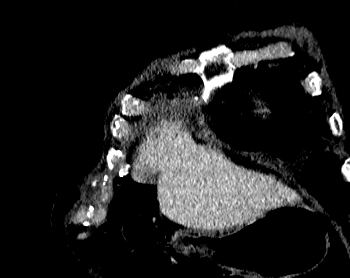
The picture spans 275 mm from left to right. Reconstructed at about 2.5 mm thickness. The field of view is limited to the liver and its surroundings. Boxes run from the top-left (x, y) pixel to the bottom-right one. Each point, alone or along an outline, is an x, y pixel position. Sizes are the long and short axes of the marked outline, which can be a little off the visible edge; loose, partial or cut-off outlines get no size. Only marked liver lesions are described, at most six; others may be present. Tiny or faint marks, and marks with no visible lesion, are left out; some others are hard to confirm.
Abdominal CT with intravenous contrast, portal venous phase, coronal reformat, liver window.
A hypoattenuating lesion is seen in the liver, subcapsular. It is hypoattenuating to the liver parenchyma by about 45 HU (80 versus 125 HU). It lies at (150, 175).